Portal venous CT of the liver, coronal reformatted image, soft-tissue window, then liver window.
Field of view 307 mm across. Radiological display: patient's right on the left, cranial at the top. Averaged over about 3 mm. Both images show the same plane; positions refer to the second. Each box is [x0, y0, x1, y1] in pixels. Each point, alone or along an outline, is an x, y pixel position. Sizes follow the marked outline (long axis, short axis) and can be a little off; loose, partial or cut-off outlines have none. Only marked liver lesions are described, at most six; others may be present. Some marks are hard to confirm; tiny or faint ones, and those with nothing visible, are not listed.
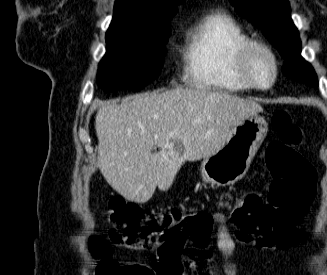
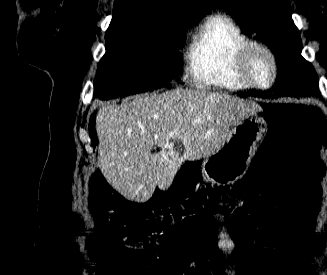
A hypoattenuating, poorly enhancing focal lesion is seen in the left liver lobe; it measures about 2.0 x 1.7 cm on this plane. It is hypoattenuating to the liver parenchyma by about 40 HU (50 versus 90 HU). Its outline runs through 170,138 178,138 182,142 184,146 184,151 180,157 175,157 174,155 170,154 167,150.